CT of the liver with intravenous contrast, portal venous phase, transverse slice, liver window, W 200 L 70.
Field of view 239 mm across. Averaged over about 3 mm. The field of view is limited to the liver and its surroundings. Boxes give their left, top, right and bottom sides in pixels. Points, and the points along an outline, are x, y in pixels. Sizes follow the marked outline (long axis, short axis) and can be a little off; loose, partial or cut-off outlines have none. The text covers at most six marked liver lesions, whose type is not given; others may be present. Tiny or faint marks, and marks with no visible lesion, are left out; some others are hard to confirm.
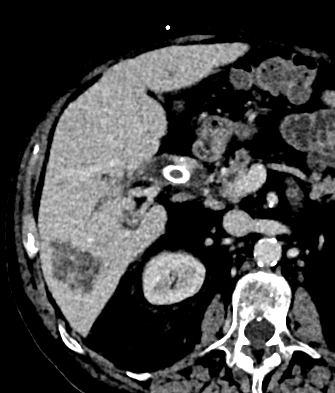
Findings: There is an oval hypoattenuating, poorly enhancing mass in the right lobe, posteriorly, measuring about 45 by 31 mm. It measures about 55 HU against about 105 HU in the liver around it. Position: left=50, top=240, right=101, bottom=292.
IMPRESSION: Oval hypoattenuating, poorly enhancing mass in the right lobe, up to 4.5 cm here.